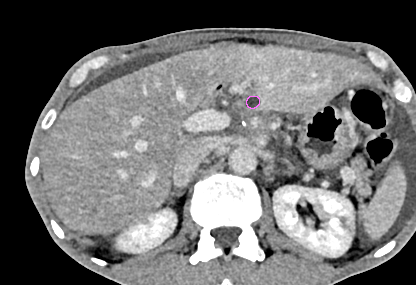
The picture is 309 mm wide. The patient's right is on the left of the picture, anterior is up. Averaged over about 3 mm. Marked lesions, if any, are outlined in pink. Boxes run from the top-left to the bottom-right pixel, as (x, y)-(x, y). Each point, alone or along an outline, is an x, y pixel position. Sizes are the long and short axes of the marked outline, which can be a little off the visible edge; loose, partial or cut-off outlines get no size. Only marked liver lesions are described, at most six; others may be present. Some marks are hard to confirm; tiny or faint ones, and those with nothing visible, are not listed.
Portal venous liver CT, transverse slice, liver window, W 200 L 50.
Description: There is a hypoattenuating lesion in the left liver lobe, measuring about 9 mm.
Impression: Hypoattenuating lesion, 9 mm, in the left liver lobe.